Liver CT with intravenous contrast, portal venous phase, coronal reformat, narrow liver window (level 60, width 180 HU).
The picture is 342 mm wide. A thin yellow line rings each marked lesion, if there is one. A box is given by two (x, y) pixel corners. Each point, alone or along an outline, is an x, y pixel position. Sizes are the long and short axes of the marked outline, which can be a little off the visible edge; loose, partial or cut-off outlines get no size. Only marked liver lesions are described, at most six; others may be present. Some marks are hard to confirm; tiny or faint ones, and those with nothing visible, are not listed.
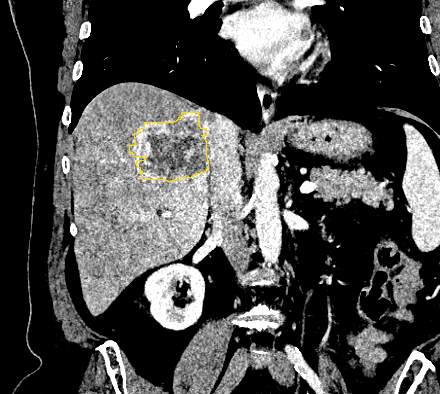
Lesion with heterogeneous contrast enhancement mainly in the right lobe, about 66 x 59 mm. It is partially enhancing, ranging from about 25 to 125 HU.